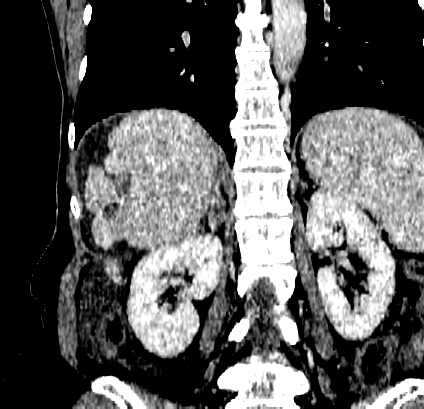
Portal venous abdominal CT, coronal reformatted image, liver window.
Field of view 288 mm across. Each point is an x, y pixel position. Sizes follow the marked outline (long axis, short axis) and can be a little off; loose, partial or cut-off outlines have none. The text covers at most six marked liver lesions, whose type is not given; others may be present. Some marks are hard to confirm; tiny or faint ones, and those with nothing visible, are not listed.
Description: This plane shows at least two marked liver lesions. (1) Hypoattenuating lesion in the right hepatic lobe, at (122, 183). (2) 14 by 11 mm ovoid poorly enhancing, hypoattenuating focal lesion in the right liver lobe, at (111, 211). Lesion 1 measures about 60 HU against about 95 HU in the liver around it.
Conclusion: Multiple liver lesions in the right lobe.